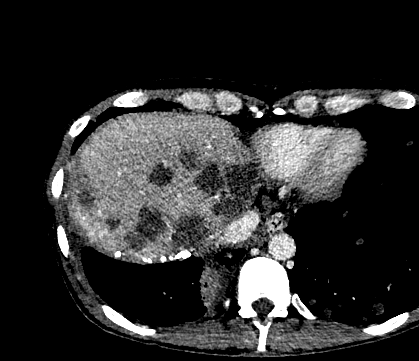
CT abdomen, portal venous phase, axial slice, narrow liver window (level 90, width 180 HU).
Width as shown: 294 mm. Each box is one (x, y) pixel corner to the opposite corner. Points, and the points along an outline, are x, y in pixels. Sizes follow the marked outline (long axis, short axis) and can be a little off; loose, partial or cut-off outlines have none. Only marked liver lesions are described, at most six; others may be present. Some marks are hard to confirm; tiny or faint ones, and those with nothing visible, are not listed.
This slice shows six marked areas, which belong to four liver lesions. (1a) Lobulated hypoattenuating part, 61 x 47 mm overall, in the liver, within (180, 151) to (260, 221). (1b) Poorly enhancing, hypoattenuating part, 35 x 23 mm, in the right liver lobe, toward the back, within (124, 207) to (167, 250). (2) Oval poorly enhancing, hypoattenuating lesion, 31 x 23 mm, mostly in the right hepatic lobe, within (171, 214) to (211, 249). (3) 17 x 16 mm rounded hypoattenuating lesion in the right liver lobe, within (150, 164) to (172, 185). (4) 16 x 12 mm ovoid poorly enhancing, hypoattenuating lesion in the right liver lobe, within (77, 186) to (93, 206). (1c) 10 x 9 mm rounded hypoattenuating part in the right liver lobe, toward the back, within (106, 216) to (119, 228). Part 1a is hypoattenuating to the liver parenchyma by about 60 HU (35 versus 95 HU). It enhances only in part, measuring from about 15 to 75 HU. It could be a cluster of lesions or two adjacent lesions that have merged.